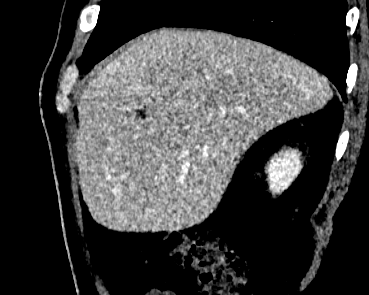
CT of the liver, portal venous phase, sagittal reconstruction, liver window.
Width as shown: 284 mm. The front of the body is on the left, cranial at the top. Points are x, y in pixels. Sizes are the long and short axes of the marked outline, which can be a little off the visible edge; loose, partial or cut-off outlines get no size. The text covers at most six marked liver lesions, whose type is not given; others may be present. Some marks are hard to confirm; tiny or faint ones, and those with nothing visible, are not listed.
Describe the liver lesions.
Hypoattenuating focal lesion in the right hepatic lobe, about 0.9 cm. It is too small to characterize.
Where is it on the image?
It lies at (141, 113).